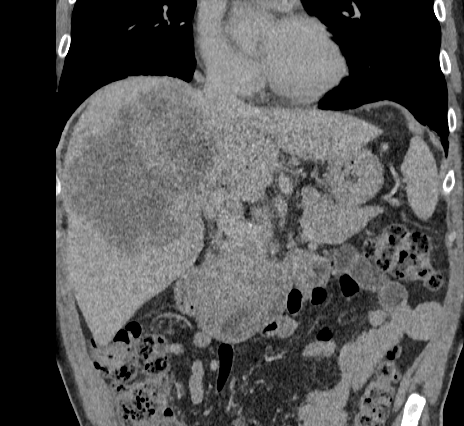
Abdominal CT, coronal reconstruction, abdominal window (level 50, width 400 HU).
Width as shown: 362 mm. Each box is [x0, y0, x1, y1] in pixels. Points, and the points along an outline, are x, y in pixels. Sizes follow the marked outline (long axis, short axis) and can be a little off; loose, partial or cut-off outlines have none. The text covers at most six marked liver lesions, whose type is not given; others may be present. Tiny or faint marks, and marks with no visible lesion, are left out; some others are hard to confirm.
FINDINGS: There is a large hypoattenuating mass lesion mostly in the right hepatic lobe. It is hypoattenuating to the liver parenchyma by about 40 HU (40 versus 80 HU). Its attenuation is heterogeneous, from about 15 to 75 HU. Location on the image: (135, 178).
Summary: Large hypoattenuating mass lesion mostly in the right hepatic lobe on this plane.